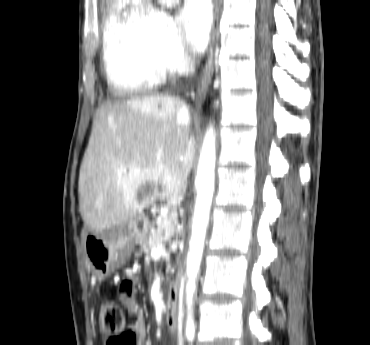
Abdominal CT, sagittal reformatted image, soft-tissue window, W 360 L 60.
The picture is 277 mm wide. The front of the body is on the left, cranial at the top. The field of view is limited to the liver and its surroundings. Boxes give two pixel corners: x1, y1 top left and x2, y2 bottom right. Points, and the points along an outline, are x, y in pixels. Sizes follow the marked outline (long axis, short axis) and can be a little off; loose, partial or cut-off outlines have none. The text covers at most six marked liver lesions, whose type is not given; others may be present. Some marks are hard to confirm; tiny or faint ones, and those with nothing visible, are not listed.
- Findings: There is a hypoattenuating lesion in the liver.
- Position: It lies at (145, 189).
- Impression: Hypoattenuating lesion in the liver.